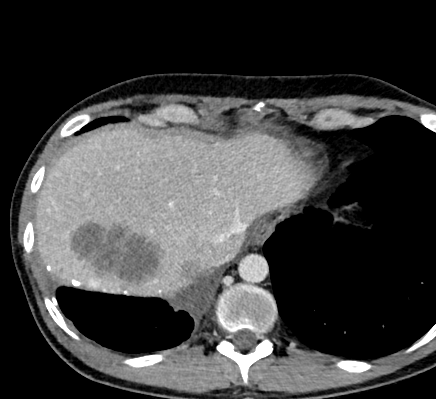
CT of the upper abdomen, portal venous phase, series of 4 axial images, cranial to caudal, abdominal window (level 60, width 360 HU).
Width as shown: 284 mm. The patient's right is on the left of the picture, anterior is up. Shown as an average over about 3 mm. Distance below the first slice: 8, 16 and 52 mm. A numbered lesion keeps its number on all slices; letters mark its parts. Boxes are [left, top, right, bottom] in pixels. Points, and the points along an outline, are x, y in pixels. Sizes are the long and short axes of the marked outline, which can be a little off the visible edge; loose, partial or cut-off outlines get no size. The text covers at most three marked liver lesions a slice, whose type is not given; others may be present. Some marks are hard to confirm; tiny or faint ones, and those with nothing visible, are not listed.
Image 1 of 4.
Two marked liver lesions are seen on this slice. (1) Oval hypoattenuating, poorly enhancing mass, 61 x 36 mm, in the right liver lobe, within [72, 222, 161, 285]. (2) 10 x 9 mm round hypoattenuating lesion in the liver, within [183, 263, 197, 277]. Lesion 1 measures about 50 HU against about 120 HU in the liver around it.
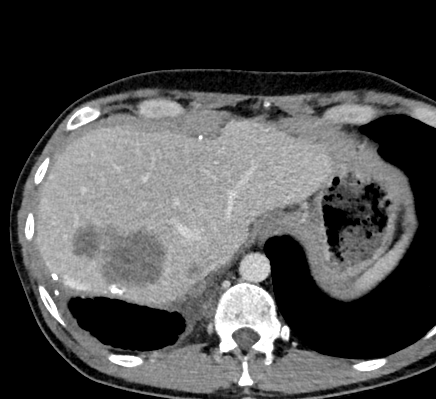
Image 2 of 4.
Two focal liver lesions are marked on this slice. (1) 62 x 41 mm hypoattenuating lesion in the right hepatic lobe, within [73, 225, 164, 287]. (2) Hypoattenuating lesion, 8 mm, in the liver, within [188, 265, 199, 275]. Lesion 1 measures about 50 HU against about 115 HU in the liver around it. It enhances only in part, measuring from about 30 to 90 HU.
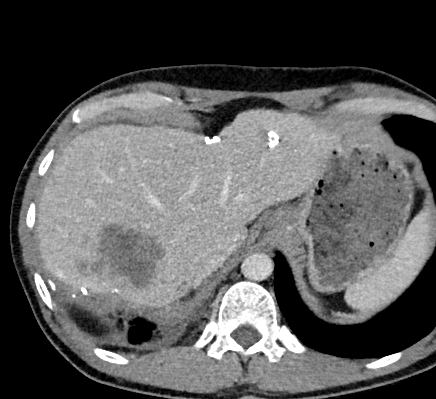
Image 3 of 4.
(1) Hypoattenuating lesion in the right liver lobe, toward the back, about 58 x 41 mm. It measures about 50 HU against about 115 HU in the liver around it. It is partially enhancing, ranging from about 25 to 95 HU. Position: [77, 224, 163, 287].
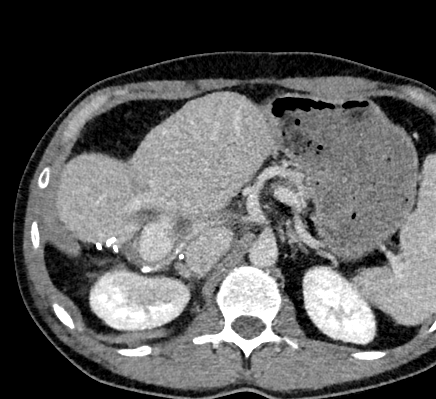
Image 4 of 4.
No liver lesion is outlined on this slice. Liver attenuation is about 115 HU.
Impression: Two marked liver lesions are seen on these slices. The largest has a longest axial diameter of 63 mm over all slices, spans 55 mm from top to bottom and holds about 67 mL.